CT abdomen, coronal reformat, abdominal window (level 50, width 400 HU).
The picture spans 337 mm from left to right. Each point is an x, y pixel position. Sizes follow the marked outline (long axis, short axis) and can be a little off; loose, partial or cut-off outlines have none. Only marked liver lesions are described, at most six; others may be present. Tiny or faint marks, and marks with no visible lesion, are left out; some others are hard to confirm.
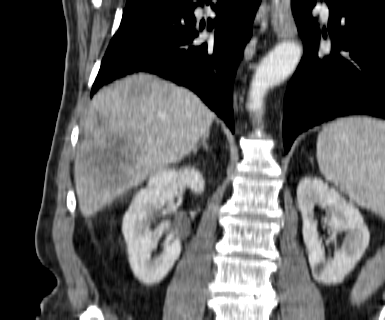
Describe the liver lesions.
Two marked liver lesions are seen on this plane. (1) Hypoattenuating lesion, 72 by 59 mm, in the right hepatic lobe, at (110, 158). (2) Hypoattenuating focal lesion in the right liver lobe, at (139, 89). Only its margin lies in this plane.
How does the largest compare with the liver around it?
Lesion 1 measures about 55 HU against about 100 HU in the liver around it. It is heterogeneous, ranging from about 25 to 85 HU.